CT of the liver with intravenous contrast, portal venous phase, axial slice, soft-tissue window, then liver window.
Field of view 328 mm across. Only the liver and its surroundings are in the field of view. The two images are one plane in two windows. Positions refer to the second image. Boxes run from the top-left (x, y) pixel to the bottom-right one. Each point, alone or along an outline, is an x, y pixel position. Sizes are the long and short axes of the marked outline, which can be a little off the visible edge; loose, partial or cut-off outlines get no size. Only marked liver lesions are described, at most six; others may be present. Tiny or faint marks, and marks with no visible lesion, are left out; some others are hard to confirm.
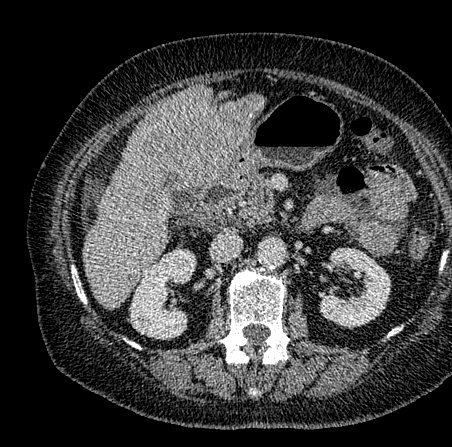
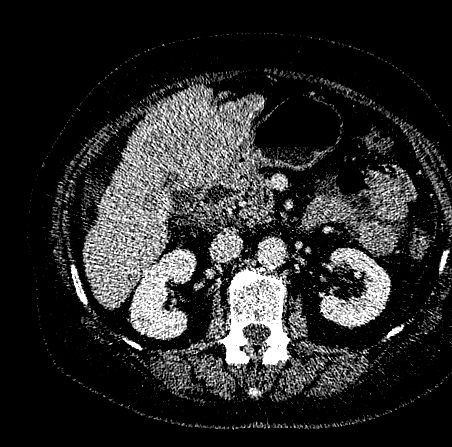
There is a poorly enhancing, hypoattenuating mass lesion in the liver. It is hypoattenuating to the liver parenchyma by about 30 HU (60 versus 90 HU). It may consist of adjoining lesions. It lies at (170, 182).